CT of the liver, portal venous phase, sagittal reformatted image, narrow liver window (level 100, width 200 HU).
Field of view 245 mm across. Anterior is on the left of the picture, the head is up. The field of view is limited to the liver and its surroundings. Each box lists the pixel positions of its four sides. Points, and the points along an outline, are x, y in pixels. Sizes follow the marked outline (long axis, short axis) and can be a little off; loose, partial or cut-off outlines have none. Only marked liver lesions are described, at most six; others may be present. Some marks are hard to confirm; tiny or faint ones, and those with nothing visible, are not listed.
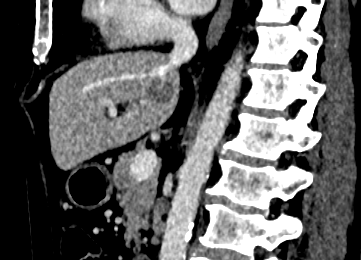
Findings: This plane shows a rounded hypoattenuating lesion in the liver, about 19 by 18 mm. Its attenuation is about 75 HU; the adjacent liver is about 110 HU. Position: left=148, top=79, right=174, bottom=103.
Conclusion: Rounded hypoattenuating lesion in the liver, 1.9 cm on this plane.